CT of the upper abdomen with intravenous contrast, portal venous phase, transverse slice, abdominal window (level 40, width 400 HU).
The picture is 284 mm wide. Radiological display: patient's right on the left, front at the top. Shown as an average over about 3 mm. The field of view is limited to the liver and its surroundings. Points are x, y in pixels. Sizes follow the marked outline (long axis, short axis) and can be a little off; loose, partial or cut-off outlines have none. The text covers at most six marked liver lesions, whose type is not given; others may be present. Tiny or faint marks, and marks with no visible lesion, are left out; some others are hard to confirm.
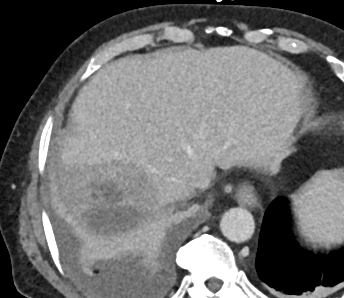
Ovoid hypoattenuating mass mainly in the right lobe, about 9.4 x 6.7 cm. Its attenuation is about 60 HU; the adjacent liver is about 100 HU. It is partially enhancing, ranging from about 20 to 85 HU.